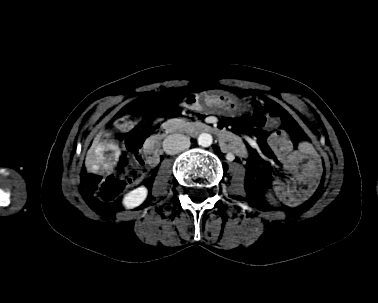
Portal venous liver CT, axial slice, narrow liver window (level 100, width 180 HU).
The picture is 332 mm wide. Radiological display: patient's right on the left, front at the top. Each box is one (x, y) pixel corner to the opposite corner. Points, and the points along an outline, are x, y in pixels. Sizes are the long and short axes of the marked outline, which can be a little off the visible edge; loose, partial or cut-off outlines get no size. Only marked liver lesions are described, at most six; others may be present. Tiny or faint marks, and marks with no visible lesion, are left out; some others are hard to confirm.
Description: This slice shows a focal lesion in the right liver lobe. This slice passes near its lower end. It shows heterogeneous contrast enhancement, from about 60 to 130 HU. Position: (108, 148).
Summary: Focal lesion in the right liver lobe.